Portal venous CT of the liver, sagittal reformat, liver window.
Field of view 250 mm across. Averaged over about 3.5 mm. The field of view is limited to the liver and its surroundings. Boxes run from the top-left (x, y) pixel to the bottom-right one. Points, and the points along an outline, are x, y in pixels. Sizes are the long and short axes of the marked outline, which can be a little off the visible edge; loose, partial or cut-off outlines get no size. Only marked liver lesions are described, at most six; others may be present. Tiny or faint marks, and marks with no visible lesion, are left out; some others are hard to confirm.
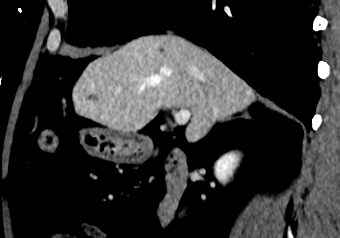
On this image: Two focal liver lesions are marked on this plane. (1) Hypoattenuating lesion, 8 x 5 mm, in the left hepatic lobe, within (87, 94) to (97, 99). (2) 3 mm hypoattenuating focal lesion in the liver, outline 161,48 163,49 163,51 160,51. At this size, both are too small to characterize.
Conclusion: Two liver lesions, the largest 8 mm on this plane.